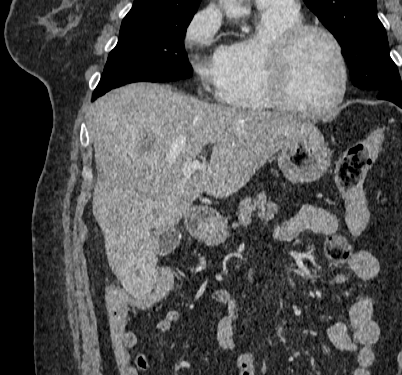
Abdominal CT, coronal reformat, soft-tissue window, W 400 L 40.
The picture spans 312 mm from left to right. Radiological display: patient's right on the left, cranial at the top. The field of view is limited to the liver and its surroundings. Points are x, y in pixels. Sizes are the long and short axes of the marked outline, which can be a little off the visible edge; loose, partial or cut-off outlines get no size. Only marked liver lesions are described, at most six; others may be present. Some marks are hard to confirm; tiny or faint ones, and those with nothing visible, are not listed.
FINDINGS: A hypoattenuating lesion is seen in the liver; it measures about 20 by 14 mm on this plane. It measures about 45 HU against about 85 HU in the liver around it.
Impression: Hypoattenuating lesion in the liver, 2.0 cm on this plane.